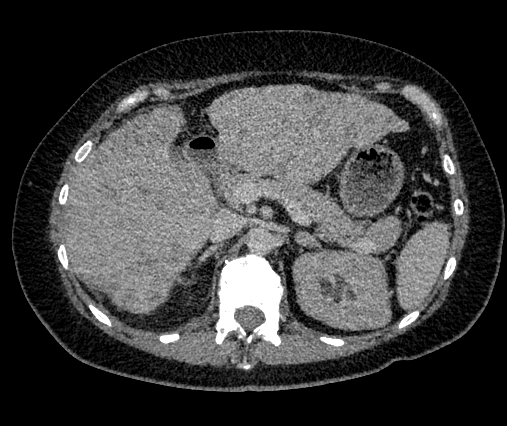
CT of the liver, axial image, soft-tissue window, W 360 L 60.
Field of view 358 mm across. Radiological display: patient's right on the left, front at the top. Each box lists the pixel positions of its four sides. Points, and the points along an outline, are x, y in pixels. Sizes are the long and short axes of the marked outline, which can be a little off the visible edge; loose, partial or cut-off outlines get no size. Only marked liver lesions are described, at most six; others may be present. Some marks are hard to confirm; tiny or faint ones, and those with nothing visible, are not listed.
Description: Four focal liver lesions are marked on this slice. (1) Hypoattenuating lesion, in the right liver lobe, toward the back, at (108, 286). (2) Hypoattenuating lesion, 8 mm, in the left liver lobe, outline (307, 91) (312, 91) (314, 95) (310, 101) (304, 98) (304, 94). (3) Hypoattenuating focal lesion, 8 x 6 mm, in the right liver lobe, posteriorly, outline (155, 293) (159, 294) (160, 297) (158, 300) (153, 301) (151, 300) (151, 296). (4) Hypoattenuating lesion, in the right hepatic lobe, at (175, 259). At this size, lesion 3 is too small to characterize. Lesion 1 is hypoattenuating to the liver parenchyma by about 25 HU (50 versus 75 HU).
Summary: Four liver lesions in both lobes on this slice. All are hypoattenuating to the liver.